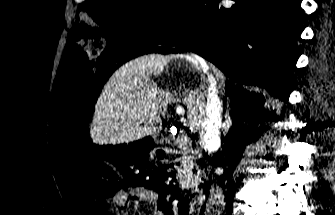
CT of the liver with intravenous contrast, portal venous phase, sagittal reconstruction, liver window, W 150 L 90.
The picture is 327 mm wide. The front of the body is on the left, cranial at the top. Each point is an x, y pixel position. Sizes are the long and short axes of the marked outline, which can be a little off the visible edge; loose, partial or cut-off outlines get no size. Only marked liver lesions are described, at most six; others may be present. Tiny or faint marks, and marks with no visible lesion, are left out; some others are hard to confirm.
Hypoattenuating, poorly enhancing mass lesion in the liver, about 50 x 41 mm. Its attenuation is about 35 HU; the adjacent liver is about 100 HU.